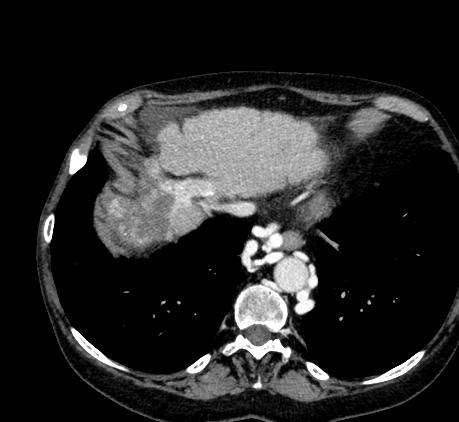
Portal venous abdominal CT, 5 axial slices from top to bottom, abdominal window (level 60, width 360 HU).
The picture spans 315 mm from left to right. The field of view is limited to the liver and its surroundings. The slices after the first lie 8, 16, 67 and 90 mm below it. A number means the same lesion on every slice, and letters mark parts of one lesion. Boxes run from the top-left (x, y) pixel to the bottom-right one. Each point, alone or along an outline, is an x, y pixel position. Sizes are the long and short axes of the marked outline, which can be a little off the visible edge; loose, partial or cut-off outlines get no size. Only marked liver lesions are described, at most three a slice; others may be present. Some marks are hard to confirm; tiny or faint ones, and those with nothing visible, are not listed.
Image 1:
(1) This slice shows a hypoattenuating, poorly enhancing mass in the right hepatic lobe. Its attenuation is about 60 HU; the adjacent liver is about 120 HU. Position: (151, 219).
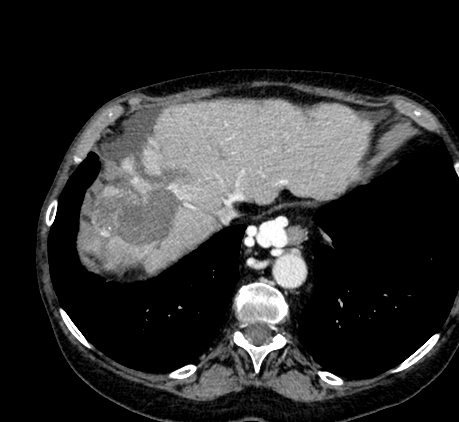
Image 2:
(1) There is a hypoattenuating, poorly enhancing mass lesion in the right liver lobe, measuring about 57 by 37 mm. Its attenuation is about 55 HU; the adjacent liver is about 115 HU. It is well defined. It lies within (96, 189) to (177, 245).
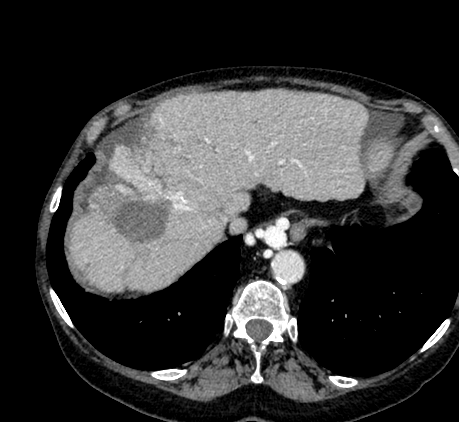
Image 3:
(1) Hypoattenuating mass in the right lobe, about 54 by 34 mm. It is hypoattenuating to the liver parenchyma by about 65 HU (50 versus 115 HU). It is partially enhancing, ranging from about 30 to 90 HU. It lies within (93, 190) to (169, 243).
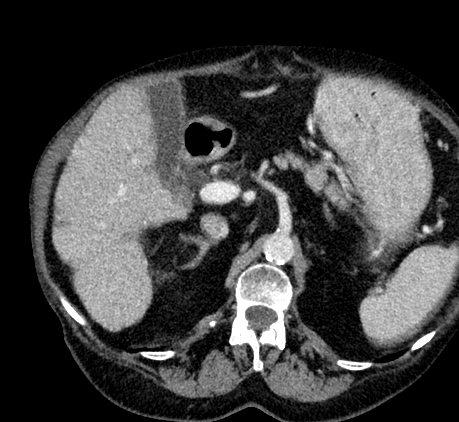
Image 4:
(2) This slice shows a hypoattenuating focal lesion in the right liver lobe. Location on the image: (61, 223).
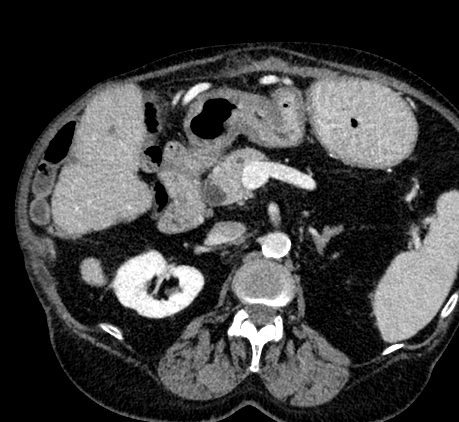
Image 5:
(3) A hypoattenuating lesion is seen in the right lobe; it measures about 3 mm on this slice. It is too small to characterize. Its bounding box is (110, 128) to (113, 131).
Summary: Three marked liver lesions are seen on these slices in the right lobe.